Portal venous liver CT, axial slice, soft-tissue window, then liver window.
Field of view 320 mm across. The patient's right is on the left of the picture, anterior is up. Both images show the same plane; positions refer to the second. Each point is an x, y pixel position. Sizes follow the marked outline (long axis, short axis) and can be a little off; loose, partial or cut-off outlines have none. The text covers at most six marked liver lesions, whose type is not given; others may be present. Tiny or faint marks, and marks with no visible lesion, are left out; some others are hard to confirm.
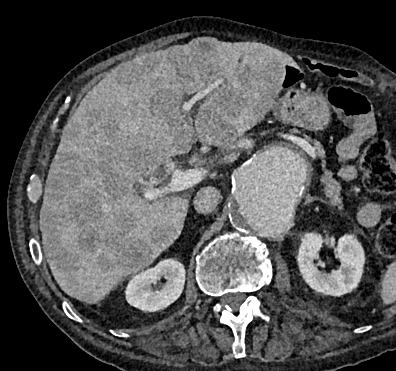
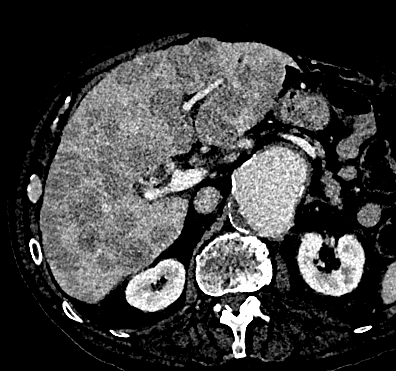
On this image: One marked liver lesion appears as at least five separate parts on this slice. (1a) Large hypoattenuating part mostly in the right hepatic lobe, at (115, 248). (1b) Large hypoattenuating part mostly in the left hepatic lobe, at (230, 81). (1c) Hypoattenuating part, 43 by 25 mm overall, in the liver, at (164, 101). (1d) Faintly hypoattenuating part in the right liver lobe, anteriorly, at (99, 121). (1e) 28 by 16 mm ovoid mildly hypoattenuating part in the liver, at (142, 157). Part 1a's attenuation is about 70 HU; the adjacent liver is about 95 HU. It could be a cluster of lesions or two adjacent lesions that have merged.